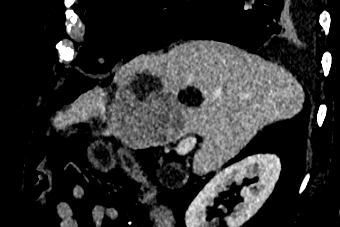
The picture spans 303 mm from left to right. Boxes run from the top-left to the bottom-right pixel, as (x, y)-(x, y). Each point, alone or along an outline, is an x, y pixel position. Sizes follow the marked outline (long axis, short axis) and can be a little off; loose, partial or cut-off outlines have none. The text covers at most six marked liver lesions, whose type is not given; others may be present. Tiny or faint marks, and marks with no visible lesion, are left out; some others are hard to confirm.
CT of the upper abdomen with intravenous contrast, portal venous phase, sagittal reconstruction, liver window.
- Findings: There are three marked areas on this plane; they are parts of two liver lesions. (1a) Hypoattenuating part, 7.3 x 6.9 cm, mostly in the right hepatic lobe, outline (141, 71) (147, 71) (159, 78) (163, 91) (168, 94) (170, 100) (181, 111) (184, 118) (184, 127) (174, 138) (163, 142) (162, 144) (136, 147) (129, 146) (119, 139) (107, 126) (103, 118) (107, 106) (116, 98) (129, 78). (2) 2.2 x 1.8 cm hypoattenuating focal lesion in the right lobe, outline (188, 86) (195, 87) (200, 92) (201, 95) (201, 102) (198, 105) (194, 105) (193, 107) (192, 105) (183, 104) (179, 100) (180, 91) (185, 89). (1b) Hypoattenuating part in the liver, at (97, 120).
- Appearance: Part 1a is hypoattenuating to the liver parenchyma by about 25 HU (75 versus 100 HU). It is partially enhancing, ranging from about 25 to 95 HU.
- Impression: Multiple liver lesions, up to 7.3 cm here. All are hypoattenuating to the liver.